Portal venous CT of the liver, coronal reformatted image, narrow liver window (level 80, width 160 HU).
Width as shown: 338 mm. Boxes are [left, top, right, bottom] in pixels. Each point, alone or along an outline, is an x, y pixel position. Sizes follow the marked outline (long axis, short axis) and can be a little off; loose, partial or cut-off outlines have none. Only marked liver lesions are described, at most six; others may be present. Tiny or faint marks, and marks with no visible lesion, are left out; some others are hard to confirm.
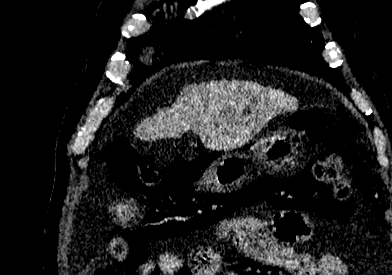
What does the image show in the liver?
Mass lesion with heterogeneous enhancement in the left lobe.
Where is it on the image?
It lies at (233, 117).